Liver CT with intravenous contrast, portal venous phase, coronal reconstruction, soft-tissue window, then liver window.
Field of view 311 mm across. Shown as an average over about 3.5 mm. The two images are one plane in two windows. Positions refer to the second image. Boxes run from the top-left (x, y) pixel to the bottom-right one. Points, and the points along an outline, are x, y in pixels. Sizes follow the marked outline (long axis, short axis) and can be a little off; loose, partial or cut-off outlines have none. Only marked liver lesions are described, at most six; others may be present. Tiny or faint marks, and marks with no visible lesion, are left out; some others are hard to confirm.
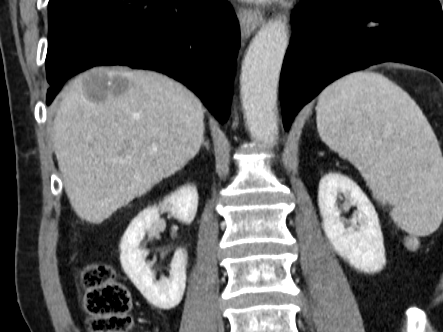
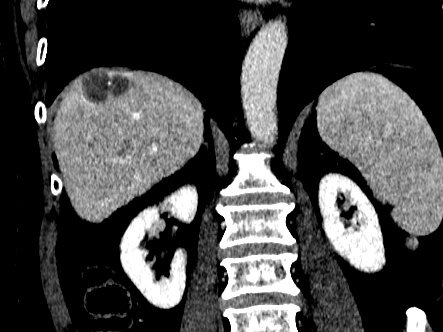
On this image: Two focal liver lesions are marked on this plane. (1) 3.3 x 2.3 cm oval hypoattenuating, poorly enhancing lesion in the right lobe, subcapsular, within (83, 70) to (129, 102). (2) Ovoid hypoattenuating lesion, 1.2 x 0.8 cm, in the right lobe, within (118, 141) to (132, 154). Lesion 1 is hypoattenuating to the liver parenchyma by about 60 HU (55 versus 115 HU). It is well defined.
Summary: Multiple liver lesions in the right lobe, up to 3.3 cm here.